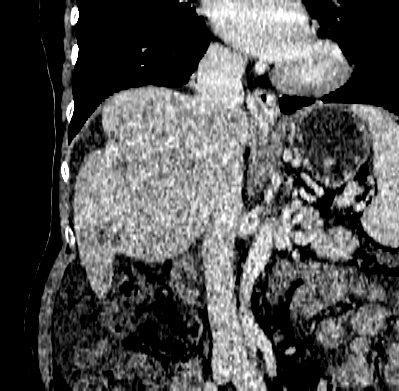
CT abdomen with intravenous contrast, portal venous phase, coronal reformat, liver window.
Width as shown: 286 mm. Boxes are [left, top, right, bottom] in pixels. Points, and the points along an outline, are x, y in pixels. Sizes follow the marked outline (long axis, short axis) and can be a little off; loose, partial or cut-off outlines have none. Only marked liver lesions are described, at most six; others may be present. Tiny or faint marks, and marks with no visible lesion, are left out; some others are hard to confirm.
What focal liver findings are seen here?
This plane shows at least four marked areas, which belong to at least three liver lesions. (1a) Mildly hypoattenuating part, in the right lobe, at (126, 160). Only its margin lies in this plane. (2) Hypoattenuating lesion in the right lobe, at (102, 237). (1b) Hypoattenuating part in the right liver lobe, at (158, 134). This plane passes near its edge. (3) Hypoattenuating lesion, in the right liver lobe, at (113, 136).
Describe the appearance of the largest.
Part 1a measures about 80 HU against about 95 HU in the liver around it.